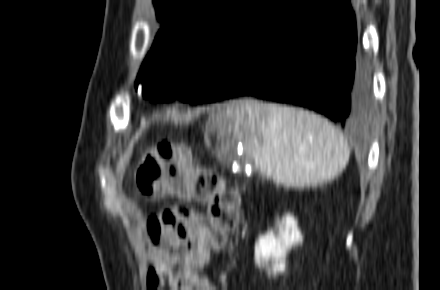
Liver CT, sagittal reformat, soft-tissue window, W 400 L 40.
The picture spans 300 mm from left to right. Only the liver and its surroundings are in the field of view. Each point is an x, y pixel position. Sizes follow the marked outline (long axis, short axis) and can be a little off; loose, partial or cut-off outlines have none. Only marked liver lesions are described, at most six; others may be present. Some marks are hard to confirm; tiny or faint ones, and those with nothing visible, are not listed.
Description: A hypoattenuating lesion is seen in the right hepatic lobe. It measures about 75 HU against about 125 HU in the liver around it. It is heterogeneous, ranging from about 40 to 110 HU. Location on the image: (247, 124).
Conclusion: Hypoattenuating lesion in the right hepatic lobe on this plane.